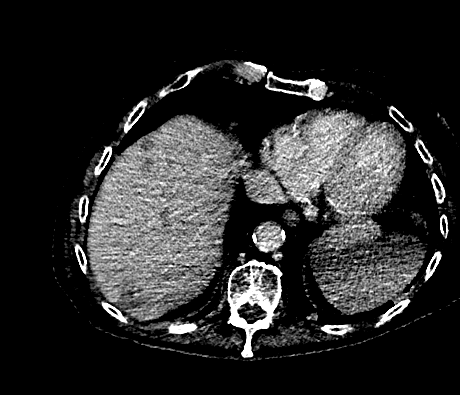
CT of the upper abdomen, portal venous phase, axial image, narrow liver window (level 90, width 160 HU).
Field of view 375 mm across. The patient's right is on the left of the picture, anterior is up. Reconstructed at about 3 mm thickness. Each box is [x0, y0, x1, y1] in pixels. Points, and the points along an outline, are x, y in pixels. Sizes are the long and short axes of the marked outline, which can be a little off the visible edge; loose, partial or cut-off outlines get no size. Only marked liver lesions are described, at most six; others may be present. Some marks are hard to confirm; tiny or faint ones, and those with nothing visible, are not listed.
On this image: Four focal liver lesions are marked on this slice. (1) 1.1 x 1.1 cm hypoattenuating focal lesion in the right hepatic lobe, toward the front, outline 145,138 148,138 153,144 148,150 144,150 140,146 141,141. (2) Round hypoattenuating lesion, 1.0 x 0.8 cm, in the right lobe, outline 146,159 150,159 153,162 152,167 149,170 143,168 143,163. (3) Hypoattenuating lesion, in the left liver lobe, at (237, 155). It is larger on the slices below. (4) Hypoattenuating focal lesion in the right liver lobe, toward the back, at (128, 292). It is larger on the slices below. Lesion 1's attenuation is about 70 HU; the adjacent liver is about 105 HU.
Conclusion: Multiple liver lesions in both lobes. All are hypoattenuating to the liver.